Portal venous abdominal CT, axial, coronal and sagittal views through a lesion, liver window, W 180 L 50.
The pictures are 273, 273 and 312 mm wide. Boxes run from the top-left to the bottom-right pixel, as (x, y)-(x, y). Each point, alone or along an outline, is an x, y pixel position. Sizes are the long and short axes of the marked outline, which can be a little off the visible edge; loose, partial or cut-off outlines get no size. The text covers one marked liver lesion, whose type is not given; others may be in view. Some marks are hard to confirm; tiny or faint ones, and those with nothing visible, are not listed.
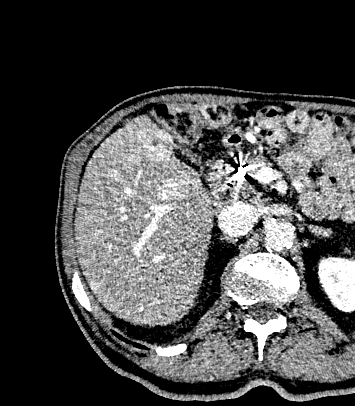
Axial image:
There is a hyperattenuating lesion in the liver. Its attenuation is about 100 HU; the adjacent liver is about 75 HU. Position: (160, 145).
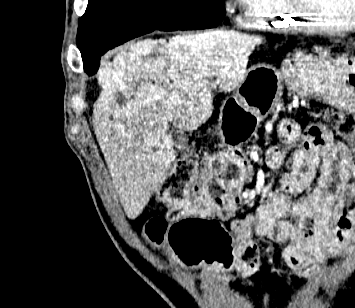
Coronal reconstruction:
Location on the image: (159, 148).
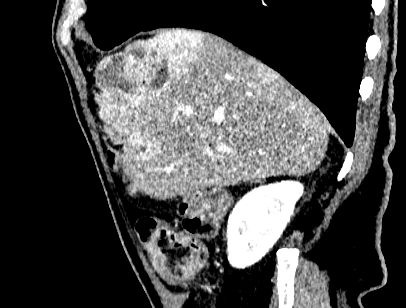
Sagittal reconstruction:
It lies at (146, 150).
Impression: Hyperattenuating lesion in the liver.